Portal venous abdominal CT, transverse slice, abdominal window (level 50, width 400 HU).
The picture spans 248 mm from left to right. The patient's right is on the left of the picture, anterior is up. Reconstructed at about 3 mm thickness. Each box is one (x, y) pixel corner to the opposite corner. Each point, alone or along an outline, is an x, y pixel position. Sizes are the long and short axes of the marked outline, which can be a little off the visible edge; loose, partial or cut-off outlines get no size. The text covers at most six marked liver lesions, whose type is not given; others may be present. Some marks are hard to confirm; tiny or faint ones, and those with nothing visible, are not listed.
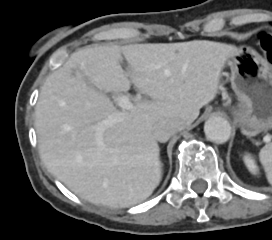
- Findings: A hypoattenuating lesion is seen in the left liver lobe; it measures about 0.5 cm on this slice. It is too small to characterize.
- Position: It lies within (174, 49) to (179, 54).
- Impression: Hypoattenuating lesion in the left liver lobe, up to 5 mm here.